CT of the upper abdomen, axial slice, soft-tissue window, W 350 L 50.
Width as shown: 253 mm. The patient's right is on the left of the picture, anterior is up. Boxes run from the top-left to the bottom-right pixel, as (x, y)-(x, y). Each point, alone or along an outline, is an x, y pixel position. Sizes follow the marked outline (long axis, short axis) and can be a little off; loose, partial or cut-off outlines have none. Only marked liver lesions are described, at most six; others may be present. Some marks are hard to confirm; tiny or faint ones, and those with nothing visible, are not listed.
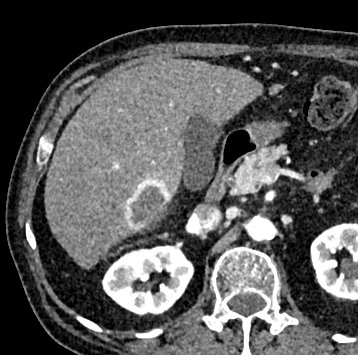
Description: This slice shows a hypoattenuating mass lesion in the right liver lobe. This slice passes near its lower end. It measures about 50 HU against about 75 HU in the liver around it. It is heterogeneous, ranging from about 25 to 85 HU. Position: (150, 200).
Conclusion: Hypoattenuating mass lesion in the right liver lobe on this slice.